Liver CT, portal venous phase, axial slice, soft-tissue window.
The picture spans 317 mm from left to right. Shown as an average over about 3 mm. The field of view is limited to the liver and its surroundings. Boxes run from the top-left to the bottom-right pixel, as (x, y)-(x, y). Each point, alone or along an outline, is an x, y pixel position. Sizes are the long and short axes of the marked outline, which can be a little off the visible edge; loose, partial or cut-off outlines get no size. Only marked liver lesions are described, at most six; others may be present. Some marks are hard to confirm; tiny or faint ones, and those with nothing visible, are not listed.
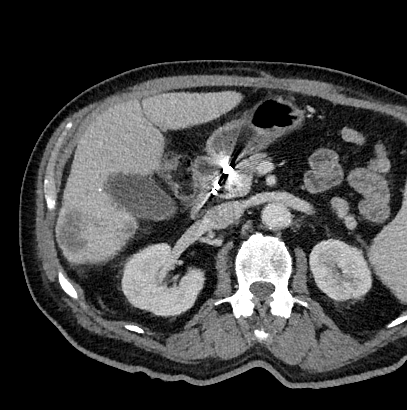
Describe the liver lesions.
One marked liver lesion appears as two separate parts on this slice. (1a) Ovoid poorly enhancing, hypoattenuating part in the right hepatic lobe, at (70, 232). It is larger on the slices above. (1b) Hypoattenuating part, in the right liver lobe, at (128, 229). It is larger on the slices above.
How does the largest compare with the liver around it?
Part 1a measures about 45 HU against about 95 HU in the liver around it.